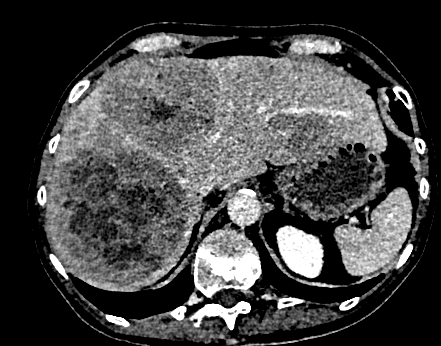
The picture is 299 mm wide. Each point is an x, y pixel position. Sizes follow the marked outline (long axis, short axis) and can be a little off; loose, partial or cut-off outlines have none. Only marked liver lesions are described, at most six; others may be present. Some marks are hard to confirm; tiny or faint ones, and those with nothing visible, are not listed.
Portal venous CT of the liver, axial slice, liver window.
There are at least three marked areas on this slice; they are parts of at least two liver lesions. (1a) Round poorly enhancing, hypoattenuating part, 96 x 86 mm, mainly in the right lobe, at (126, 214). (1b) 88 x 69 mm mildly hypoattenuating part in the liver, at (169, 105). (2) Hypoattenuating lesion, 46 x 33 mm, in the left lobe, at (310, 135). Part 1a is hypoattenuating to the liver parenchyma by about 35 HU (50 versus 85 HU).